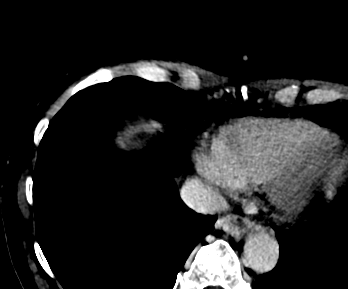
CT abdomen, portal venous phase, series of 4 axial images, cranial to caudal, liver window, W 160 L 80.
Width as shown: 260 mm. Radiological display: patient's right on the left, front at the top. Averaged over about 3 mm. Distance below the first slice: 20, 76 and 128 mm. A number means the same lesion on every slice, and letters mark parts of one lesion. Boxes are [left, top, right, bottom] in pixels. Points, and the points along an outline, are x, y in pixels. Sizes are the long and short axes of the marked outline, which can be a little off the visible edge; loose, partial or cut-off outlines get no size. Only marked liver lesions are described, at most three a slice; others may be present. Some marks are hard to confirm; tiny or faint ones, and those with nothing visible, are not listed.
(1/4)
(1) A hypoattenuating lesion is seen in the liver, subcapsular. It is larger on the slices below. It measures about 10 HU against about 85 HU in the liver around it. Position: (141, 138).
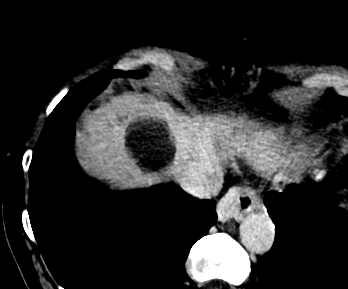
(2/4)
(1) Hypoattenuating focal lesion in the liver, about 4.4 x 3.6 cm. It measures about 10 HU against about 95 HU in the liver around it. Its bounding box is [126, 117, 174, 171].
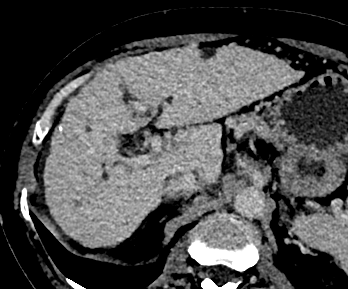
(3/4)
(2) There is a hypoattenuating lesion in the left hepatic lobe, subcapsular, measuring about 1.2 x 1.0 cm. Its attenuation is about 20 HU; the adjacent liver is about 95 HU. It is well defined. Its bounding box is [200, 46, 215, 59].
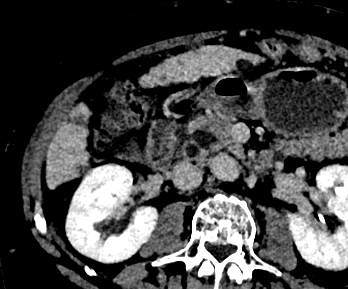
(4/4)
(3) An ovoid hypoattenuating focal lesion is seen in the left hepatic lobe; it measures about 1.2 x 0.9 cm on this slice. It is hypoattenuating to the liver parenchyma by about 75 HU (15 versus 90 HU). Position: [236, 59, 251, 70].
Conclusion: Three marked liver lesions are seen on these slices.